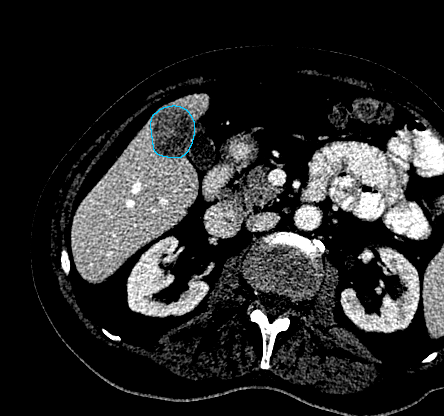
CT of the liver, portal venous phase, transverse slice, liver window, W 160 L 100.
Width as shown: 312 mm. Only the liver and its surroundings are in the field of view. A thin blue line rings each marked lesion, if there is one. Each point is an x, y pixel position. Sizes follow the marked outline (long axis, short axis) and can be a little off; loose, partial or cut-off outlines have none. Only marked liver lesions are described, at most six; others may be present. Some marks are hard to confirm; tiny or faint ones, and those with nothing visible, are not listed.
Description: A poorly enhancing, hypoattenuating mass lesion is seen in the liver; it measures about 36 x 32 mm on this slice. It measures about 60 HU against about 115 HU in the liver around it.
Summary: Poorly enhancing, hypoattenuating mass lesion in the liver, up to 3.6 cm here.